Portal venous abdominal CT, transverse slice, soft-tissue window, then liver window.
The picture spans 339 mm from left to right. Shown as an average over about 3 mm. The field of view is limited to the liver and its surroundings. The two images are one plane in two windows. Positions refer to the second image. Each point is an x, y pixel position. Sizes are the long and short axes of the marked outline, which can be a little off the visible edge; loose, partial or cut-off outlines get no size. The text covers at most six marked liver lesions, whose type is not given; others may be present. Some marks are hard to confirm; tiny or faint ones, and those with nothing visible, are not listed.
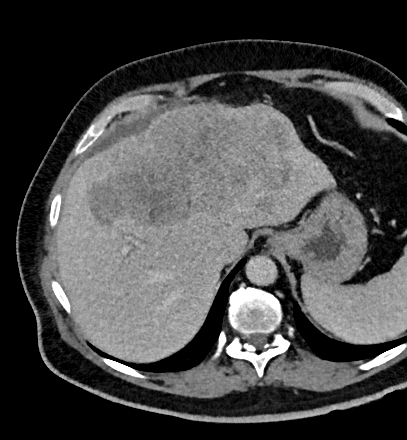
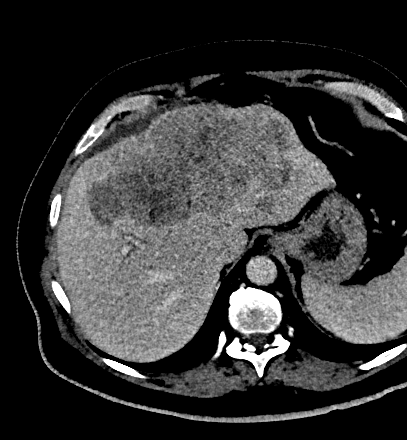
- Findings: Hypoattenuating lesion in the liver, about 18.1 x 8.7 cm.
- Appearance: It is hypoattenuating to the liver parenchyma by about 25 HU (70 versus 95 HU).
- Impression: Hypoattenuating lesion, 18.1 cm, in the liver.